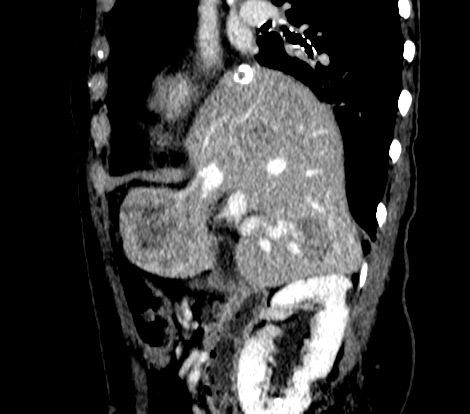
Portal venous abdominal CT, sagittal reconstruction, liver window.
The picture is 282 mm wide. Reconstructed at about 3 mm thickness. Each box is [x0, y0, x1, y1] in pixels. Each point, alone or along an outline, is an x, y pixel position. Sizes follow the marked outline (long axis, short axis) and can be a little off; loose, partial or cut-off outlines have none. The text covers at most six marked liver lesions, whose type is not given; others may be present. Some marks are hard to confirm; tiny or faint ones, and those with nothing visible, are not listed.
On this image: At least two marked liver lesions are seen on this plane. (1) 52 by 39 mm oval slightly hypoattenuating mass in the liver, within [123, 190, 193, 268]. (2) 25 by 17 mm hypoattenuating lesion in the right lobe, within [301, 220, 330, 259]. Lesion 1 is hypoattenuating to the liver parenchyma by about 15 HU (90 versus 105 HU).
Summary: Multiple liver lesions, up to 5.2 cm here.